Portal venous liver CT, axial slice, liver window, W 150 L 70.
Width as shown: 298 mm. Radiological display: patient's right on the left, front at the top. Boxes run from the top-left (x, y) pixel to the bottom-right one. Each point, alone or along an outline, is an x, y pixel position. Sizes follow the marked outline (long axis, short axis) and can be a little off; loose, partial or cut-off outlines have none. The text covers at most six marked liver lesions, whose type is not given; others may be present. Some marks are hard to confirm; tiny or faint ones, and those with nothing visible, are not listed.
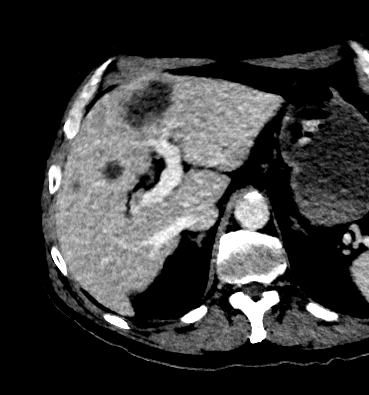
Three focal liver lesions are marked on this slice. (1) Ovoid hypoattenuating lesion, 4.8 x 3.3 cm, in the liver, outline 152,80 167,81 171,84 172,88 170,96 171,104 165,116 159,123 153,123 140,128 133,127 123,119 121,115 122,110 120,104 134,91 143,88. (2) Rounded hypoattenuating lesion, 1.7 x 1.6 cm, in the right lobe, outline 111,161 118,162 123,169 121,174 117,178 109,180 105,178 102,170 105,165. (3) Hypoattenuating lesion, in the right liver lobe, at (75, 185). This slice passes near its lower end. Lesion 1's attenuation is about 25 HU; the adjacent liver is about 80 HU.